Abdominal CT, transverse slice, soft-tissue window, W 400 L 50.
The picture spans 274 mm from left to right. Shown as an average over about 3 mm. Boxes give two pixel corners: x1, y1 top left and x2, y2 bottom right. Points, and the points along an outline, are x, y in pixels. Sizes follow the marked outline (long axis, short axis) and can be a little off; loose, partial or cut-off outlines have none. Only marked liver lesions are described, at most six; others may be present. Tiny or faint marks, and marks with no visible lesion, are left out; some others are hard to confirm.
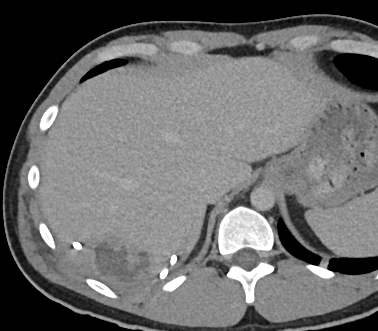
A hypoattenuating mass lesion is seen in the right hepatic lobe, posteriorly. It is hypoattenuating to the liver parenchyma by about 40 HU (35 versus 75 HU). It is heterogeneous, ranging from about 10 to 70 HU. Position: (116, 258).